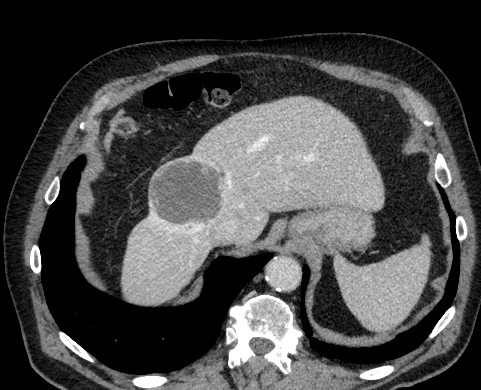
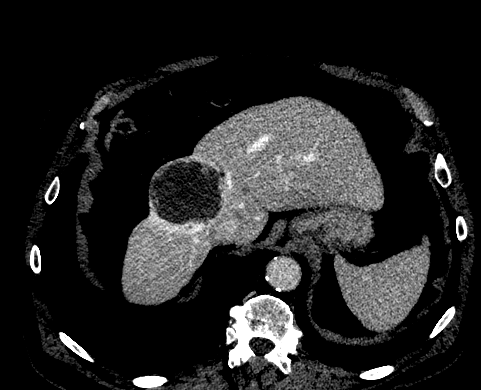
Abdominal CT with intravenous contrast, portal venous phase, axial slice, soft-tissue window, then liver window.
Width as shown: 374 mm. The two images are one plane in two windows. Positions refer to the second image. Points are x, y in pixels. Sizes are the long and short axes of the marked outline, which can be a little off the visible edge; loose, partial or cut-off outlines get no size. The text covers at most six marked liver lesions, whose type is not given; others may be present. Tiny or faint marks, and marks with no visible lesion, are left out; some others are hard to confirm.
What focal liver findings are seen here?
There is a round hypoattenuating lesion in the liver, subcapsular, measuring about 60 by 51 mm.
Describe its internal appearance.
It is hypoattenuating to the liver parenchyma by about 95 HU (40 versus 135 HU). It is well circumscribed.